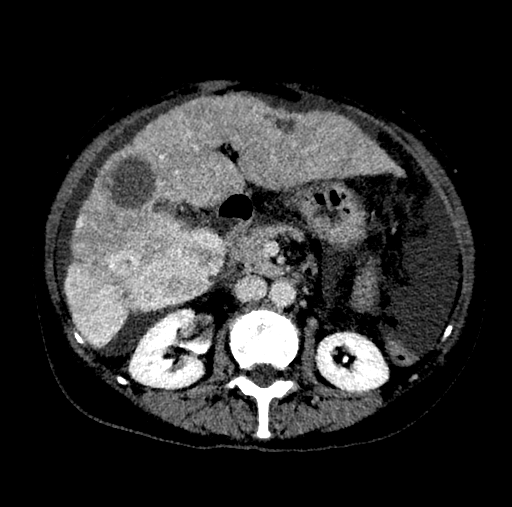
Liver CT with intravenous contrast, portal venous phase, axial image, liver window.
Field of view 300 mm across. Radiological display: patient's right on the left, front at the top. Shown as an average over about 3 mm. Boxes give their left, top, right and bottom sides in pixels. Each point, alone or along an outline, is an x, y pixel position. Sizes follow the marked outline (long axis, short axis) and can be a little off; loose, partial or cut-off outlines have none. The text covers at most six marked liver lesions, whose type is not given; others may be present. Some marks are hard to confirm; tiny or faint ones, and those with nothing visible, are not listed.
- Findings: This slice shows at least four marked liver lesions. (1) Round hypoattenuating, poorly enhancing mass, 32 x 31 mm, mainly in the right lobe, outline (127, 156) (136, 156) (146, 161) (150, 165) (154, 176) (154, 190) (152, 196) (139, 207) (131, 208) (117, 205) (101, 186) (102, 178) (109, 166) (115, 160). (2) Hypoattenuating lesion, in the liver, at (203, 254). (3) 12 x 10 mm hypoattenuating lesion in the left liver lobe, outline (285, 115) (292, 117) (295, 122) (290, 131) (284, 131) (275, 124) (276, 119). (4) Hypoattenuating, poorly enhancing lesion, 10 x 6 mm, in the liver, outline (159, 201) (167, 201) (170, 208) (166, 211) (156, 210) (155, 205).
- Appearance: Lesion 1 is hypoattenuating to the liver parenchyma by about 55 HU (40 versus 95 HU).
- Impression: Multiple liver lesions in both lobes, up to 3.2 cm here. All are hypoattenuating to the liver.